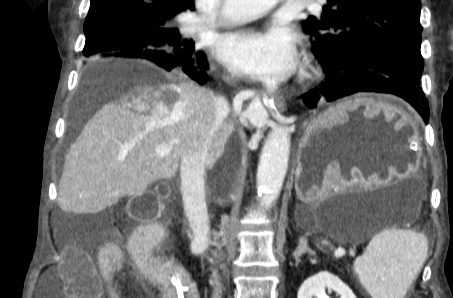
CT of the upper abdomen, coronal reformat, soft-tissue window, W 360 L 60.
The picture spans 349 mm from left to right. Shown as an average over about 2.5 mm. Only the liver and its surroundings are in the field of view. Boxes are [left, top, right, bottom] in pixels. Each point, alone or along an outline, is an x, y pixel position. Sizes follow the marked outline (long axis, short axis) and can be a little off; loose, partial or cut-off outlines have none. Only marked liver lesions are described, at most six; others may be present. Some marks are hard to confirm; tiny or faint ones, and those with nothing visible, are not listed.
There is a hypoattenuating mass in the right hepatic lobe. It is hypoattenuating to the liver parenchyma by about 50 HU (75 versus 125 HU). It is heterogeneous, ranging from about 45 to 110 HU. It lies at (156, 92).